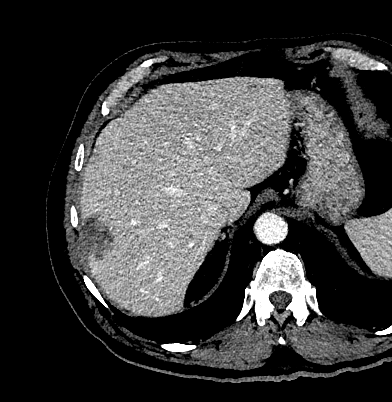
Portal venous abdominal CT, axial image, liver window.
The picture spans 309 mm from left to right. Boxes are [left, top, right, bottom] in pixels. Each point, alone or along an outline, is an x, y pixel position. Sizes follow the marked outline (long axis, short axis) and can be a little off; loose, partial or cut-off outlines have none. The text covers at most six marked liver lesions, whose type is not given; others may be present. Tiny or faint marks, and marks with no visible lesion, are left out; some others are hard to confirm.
Findings: There is a poorly enhancing, hypoattenuating lesion in the right liver lobe. It is larger on the slices below. It measures about 55 HU against about 110 HU in the liver around it. It lies at (96, 238).
Impression: Poorly enhancing, hypoattenuating lesion in the right liver lobe on this slice.